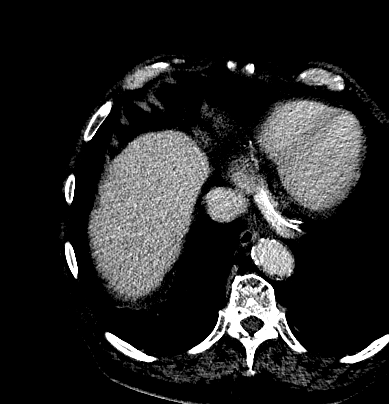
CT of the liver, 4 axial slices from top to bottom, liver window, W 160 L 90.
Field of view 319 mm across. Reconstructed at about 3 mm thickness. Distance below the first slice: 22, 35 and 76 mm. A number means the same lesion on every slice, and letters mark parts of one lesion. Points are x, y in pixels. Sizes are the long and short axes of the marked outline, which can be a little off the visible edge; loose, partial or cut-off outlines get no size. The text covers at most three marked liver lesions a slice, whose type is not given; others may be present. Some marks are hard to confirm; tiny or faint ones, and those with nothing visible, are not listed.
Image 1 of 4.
No marked lesion here. The liver measures about 105 HU.
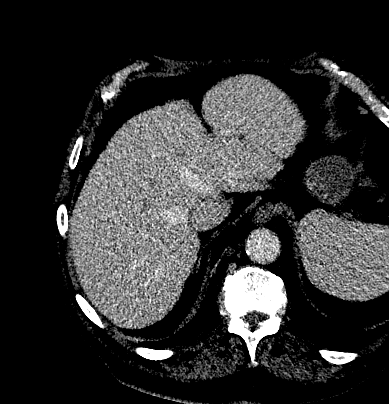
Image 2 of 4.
(1) This slice shows a hypoattenuating lesion in the left hepatic lobe, about 0.4 cm. At this size it is too small to characterize. It lies at (241, 137).
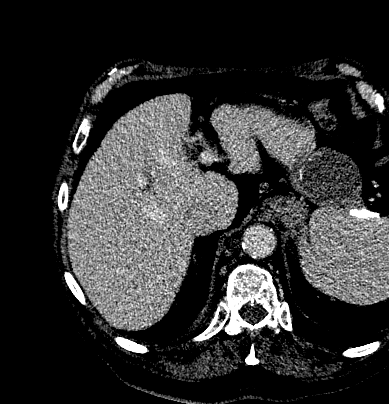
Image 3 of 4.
(2) This slice shows a hypoattenuating lesion in the left lobe, about 6.0 x 4.7 cm. It is hypoattenuating to the liver parenchyma by about 55 HU (45 versus 100 HU).
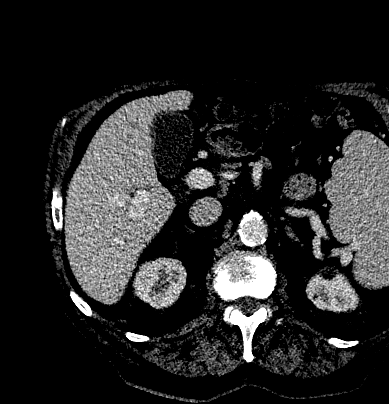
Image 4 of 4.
No liver lesion is outlined on this slice. The liver measures about 100 HU.
Impression: Two liver lesions are marked in the scan in the left lobe.